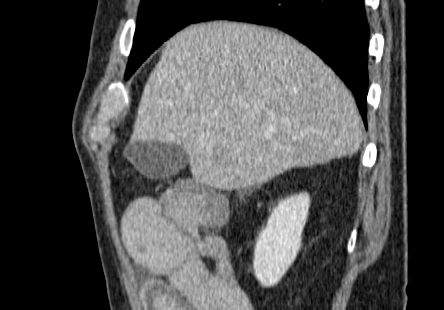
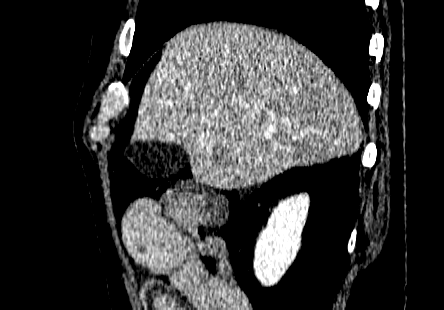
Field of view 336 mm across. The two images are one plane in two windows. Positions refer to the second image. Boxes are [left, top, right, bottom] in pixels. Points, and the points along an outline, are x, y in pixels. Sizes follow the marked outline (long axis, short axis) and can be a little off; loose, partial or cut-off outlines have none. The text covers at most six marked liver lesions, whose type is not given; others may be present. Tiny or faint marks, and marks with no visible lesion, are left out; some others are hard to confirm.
CT abdomen, portal venous phase, sagittal reconstruction, shown in an abdominal window and a narrow liver window.
Description: Two focal liver lesions are marked on this plane. (1) 28 by 21 mm oval slightly hypoattenuating focal lesion in the right liver lobe, subcapsular, within [292, 135, 328, 164]. (2) 18 by 15 mm hypoattenuating lesion in the right lobe, within [212, 145, 231, 168]. Lesion 1 is hypoattenuating to the liver parenchyma by about 15 HU (80 versus 95 HU).
Conclusion: Multiple liver lesions in the right lobe, up to 2.8 cm here.